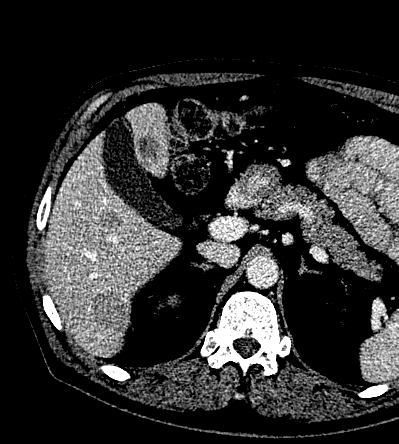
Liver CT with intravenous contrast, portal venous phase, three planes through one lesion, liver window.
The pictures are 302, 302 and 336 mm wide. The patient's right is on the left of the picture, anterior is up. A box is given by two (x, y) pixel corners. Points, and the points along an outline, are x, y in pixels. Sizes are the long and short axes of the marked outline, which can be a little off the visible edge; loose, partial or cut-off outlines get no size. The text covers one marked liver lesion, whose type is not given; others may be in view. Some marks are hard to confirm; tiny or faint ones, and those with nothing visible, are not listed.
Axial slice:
Rounded hypoattenuating lesion in the liver, about 21 by 19 mm. It measures about 60 HU against about 95 HU in the liver around it. It lies within (136, 136)-(160, 163).
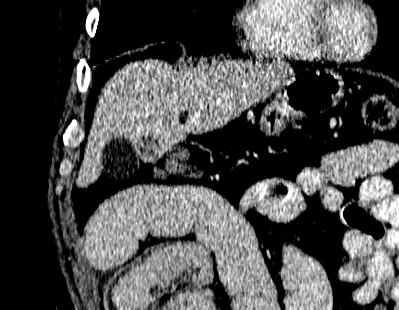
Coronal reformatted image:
21 by 19 mm. Location on the image: (136, 133)-(160, 160).
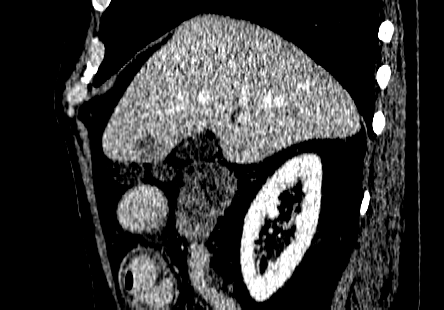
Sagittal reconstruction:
Position: (148, 147).
IMPRESSION: Rounded hypoattenuating lesion in the liver.